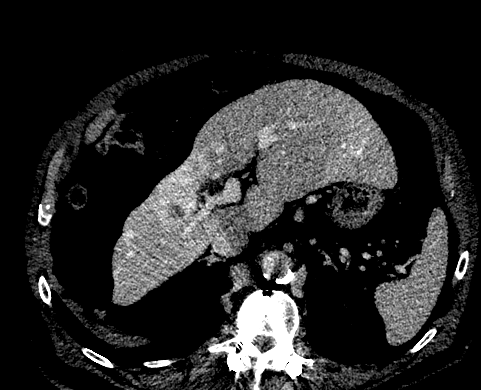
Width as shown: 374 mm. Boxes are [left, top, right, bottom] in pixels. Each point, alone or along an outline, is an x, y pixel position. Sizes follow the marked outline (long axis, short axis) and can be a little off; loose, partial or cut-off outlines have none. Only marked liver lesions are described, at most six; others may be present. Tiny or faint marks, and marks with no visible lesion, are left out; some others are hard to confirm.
Portal venous liver CT, axial image, narrow liver window (level 120, width 200 HU).
Description: There is a hypoattenuating focal lesion in the liver. It is larger on the slices above. Position: (176, 210).
IMPRESSION: Hypoattenuating focal lesion in the liver.